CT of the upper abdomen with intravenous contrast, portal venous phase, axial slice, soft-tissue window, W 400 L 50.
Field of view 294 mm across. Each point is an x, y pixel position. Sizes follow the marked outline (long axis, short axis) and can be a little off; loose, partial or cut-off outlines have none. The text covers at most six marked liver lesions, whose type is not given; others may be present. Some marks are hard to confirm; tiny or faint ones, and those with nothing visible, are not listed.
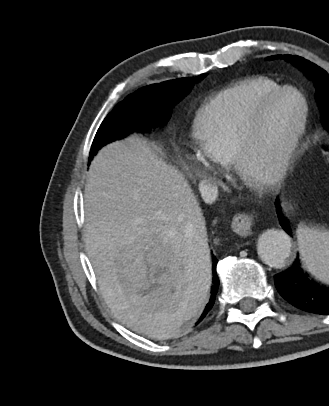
{"findings": "Rounded hypoattenuating lesion in the right lobe, about 7.5 x 6.4 cm.", "appearance": "It measures about 75 HU against about 95 HU in the liver around it.", "impression": "Rounded hypoattenuating lesion in the right lobe, 7.5 cm on this slice."}